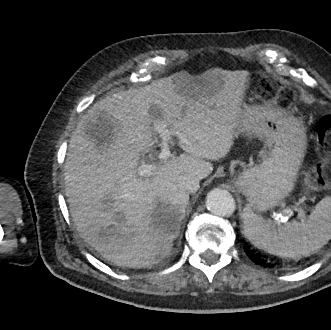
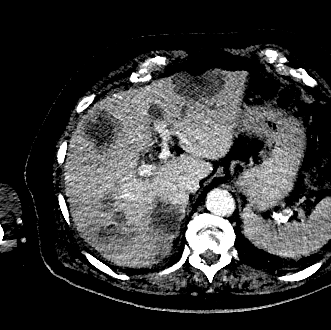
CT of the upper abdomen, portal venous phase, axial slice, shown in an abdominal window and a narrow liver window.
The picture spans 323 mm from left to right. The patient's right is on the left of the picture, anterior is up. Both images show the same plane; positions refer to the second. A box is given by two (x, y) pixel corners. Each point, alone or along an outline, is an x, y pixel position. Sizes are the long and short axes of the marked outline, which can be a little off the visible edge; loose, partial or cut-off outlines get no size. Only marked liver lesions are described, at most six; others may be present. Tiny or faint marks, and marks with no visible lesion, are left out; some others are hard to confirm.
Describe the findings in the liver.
This slice shows five marked areas, which belong to four liver lesions. (1) Hypoattenuating lesion, in the left liver lobe, at (198, 84). (2) Round poorly enhancing, hypoattenuating lesion, 4.5 x 3.8 cm, in the right liver lobe, outline (95, 109) (105, 110) (117, 119) (121, 124) (121, 136) (120, 138) (109, 151) (106, 153) (98, 153) (95, 151) (93, 149) (91, 143) (85, 138) (82, 129) (83, 121). (3a) Poorly enhancing, hypoattenuating part, 4.4 x 3.4 cm, mostly in the right hepatic lobe, outline (155, 197) (160, 197) (172, 204) (177, 205) (180, 208) (182, 213) (182, 217) (177, 233) (174, 236) (165, 240) (162, 240) (157, 236) (152, 234) (149, 228) (149, 214) (152, 208) (153, 200). (3b) Hypoattenuating part, in the right liver lobe, toward the back, at (113, 232). (4) 1.7 x 1.4 cm hypoattenuating lesion in the liver, outline (152, 104) (156, 104) (162, 109) (163, 112) (162, 118) (153, 119) (151, 117) (148, 110).
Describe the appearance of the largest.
Lesion 1's attenuation is about 30 HU; the adjacent liver is about 75 HU. It is heterogeneous, ranging from about -100 to 45 HU.